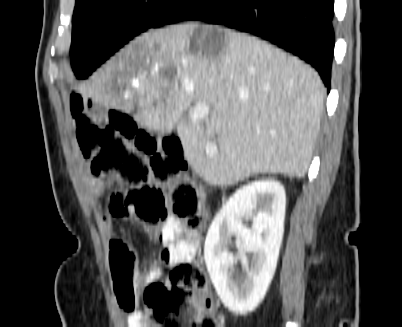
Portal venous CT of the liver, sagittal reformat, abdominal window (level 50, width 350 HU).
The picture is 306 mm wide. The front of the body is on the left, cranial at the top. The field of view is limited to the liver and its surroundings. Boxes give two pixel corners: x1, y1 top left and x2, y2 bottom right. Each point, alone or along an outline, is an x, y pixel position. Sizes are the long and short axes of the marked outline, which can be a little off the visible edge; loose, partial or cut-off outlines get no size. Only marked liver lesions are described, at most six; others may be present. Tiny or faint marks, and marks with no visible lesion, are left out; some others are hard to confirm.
This plane shows two marked liver lesions. (1) Lesion with heterogeneous enhancement in the liver, subcapsular, at (142, 80). (2) 31 by 31 mm poorly enhancing, hypoattenuating mass in the right liver lobe, abutting the liver capsule, within x1=189 y1=24 x2=228 y2=62. Lesion 1's values run from about 50 to 140 HU.